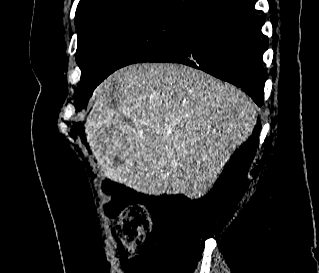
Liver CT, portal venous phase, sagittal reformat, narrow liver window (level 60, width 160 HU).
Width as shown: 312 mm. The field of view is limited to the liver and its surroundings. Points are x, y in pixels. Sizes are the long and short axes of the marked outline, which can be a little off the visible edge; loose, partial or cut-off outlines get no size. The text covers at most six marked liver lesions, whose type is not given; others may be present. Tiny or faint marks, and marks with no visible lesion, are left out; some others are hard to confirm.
On this image: This plane shows two marked liver lesions. (1) Faintly hypoattenuating mass in the right lobe, anteriorly, at (110, 141). (2) Mildly hypoattenuating lesion, in the right lobe, anteriorly, at (112, 90). Lesion 1 measures about 65 HU against about 80 HU in the liver around it. Its outline is notched, as when neighboring lesions touch.
IMPRESSION: Multiple liver lesions in the right lobe.